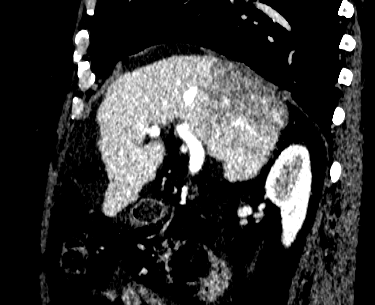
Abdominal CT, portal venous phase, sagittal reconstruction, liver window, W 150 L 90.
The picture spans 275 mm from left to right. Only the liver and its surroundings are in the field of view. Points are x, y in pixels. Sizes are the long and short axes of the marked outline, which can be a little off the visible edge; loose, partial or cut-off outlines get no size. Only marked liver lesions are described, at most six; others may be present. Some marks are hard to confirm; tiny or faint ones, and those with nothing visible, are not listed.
- Findings: Lobulated hypoattenuating lesion in the right liver lobe, subcapsular.
- Appearance: It measures about 90 HU against about 110 HU in the liver around it. It could be a cluster of lesions or two adjacent lesions that have merged.
- Position: It lies at (229, 80).
- Impression: Lobulated hypoattenuating lesion in the right liver lobe.